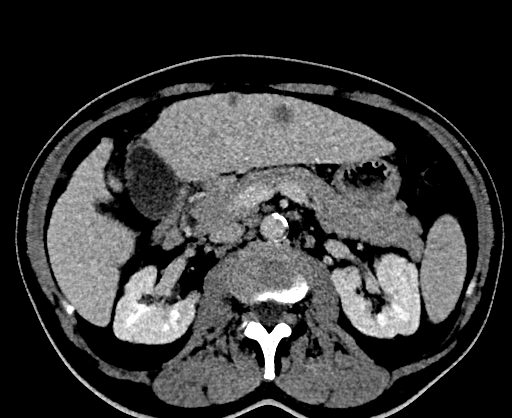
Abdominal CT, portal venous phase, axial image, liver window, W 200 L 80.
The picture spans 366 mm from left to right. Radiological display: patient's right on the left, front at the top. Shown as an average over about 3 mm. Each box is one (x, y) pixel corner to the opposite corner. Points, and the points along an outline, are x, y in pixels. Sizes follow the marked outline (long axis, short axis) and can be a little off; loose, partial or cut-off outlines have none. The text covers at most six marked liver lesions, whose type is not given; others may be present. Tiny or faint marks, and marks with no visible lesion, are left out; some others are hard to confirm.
On this image: Two focal liver lesions are marked on this slice. (1) 16 x 15 mm rounded poorly enhancing, hypoattenuating lesion in the left hepatic lobe, within (272, 104) to (293, 125). (2) Hypoattenuating lesion, 8 x 6 mm, in the left lobe, within (229, 95) to (236, 105). Lesion 2 is too small to characterize. Lesion 1's attenuation is about 60 HU; the adjacent liver is about 100 HU.
Summary: Multiple liver lesions in the left lobe, up to 1.6 cm here.